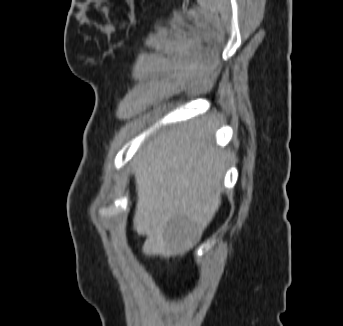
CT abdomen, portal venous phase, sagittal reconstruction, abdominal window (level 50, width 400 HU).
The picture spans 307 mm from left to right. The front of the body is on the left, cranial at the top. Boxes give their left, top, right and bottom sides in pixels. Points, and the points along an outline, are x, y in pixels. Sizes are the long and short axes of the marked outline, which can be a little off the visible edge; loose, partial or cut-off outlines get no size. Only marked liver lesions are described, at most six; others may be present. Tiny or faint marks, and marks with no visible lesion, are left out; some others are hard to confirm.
{"findings": "There is a hypoattenuating lesion in the right hepatic lobe.", "appearance": "It is hypoattenuating to the liver parenchyma by about 25 HU (50 versus 75 HU).", "position": "(179, 229).", "impression": "Hypoattenuating lesion in the right hepatic lobe."}